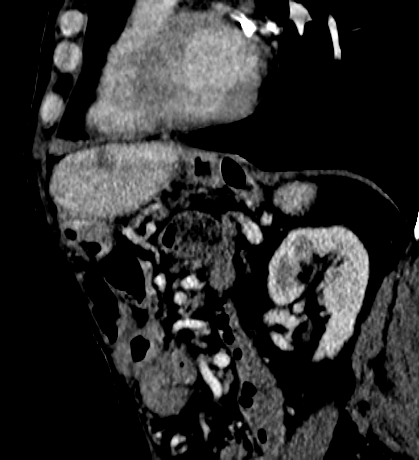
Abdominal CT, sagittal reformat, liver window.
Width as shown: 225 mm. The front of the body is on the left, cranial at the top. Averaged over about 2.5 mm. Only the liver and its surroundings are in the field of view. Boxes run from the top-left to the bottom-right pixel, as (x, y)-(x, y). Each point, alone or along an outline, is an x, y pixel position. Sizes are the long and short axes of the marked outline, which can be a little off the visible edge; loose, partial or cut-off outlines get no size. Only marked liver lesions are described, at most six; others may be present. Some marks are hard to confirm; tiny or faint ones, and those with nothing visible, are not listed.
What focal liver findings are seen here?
Hypoattenuating lesion in the left hepatic lobe, about 11 x 9 mm.
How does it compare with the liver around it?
It measures about 65 HU against about 95 HU in the liver around it.
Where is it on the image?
Location on the image: (97, 151)-(112, 168).